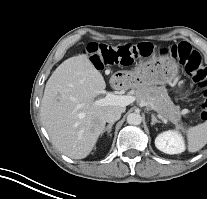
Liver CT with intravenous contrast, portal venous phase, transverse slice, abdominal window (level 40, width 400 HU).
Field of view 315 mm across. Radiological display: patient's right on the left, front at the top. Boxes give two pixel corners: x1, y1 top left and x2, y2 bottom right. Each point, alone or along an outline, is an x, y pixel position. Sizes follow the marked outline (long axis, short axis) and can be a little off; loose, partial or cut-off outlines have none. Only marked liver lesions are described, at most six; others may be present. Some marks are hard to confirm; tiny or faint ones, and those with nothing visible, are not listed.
FINDINGS: This slice shows three marked liver lesions. (1) Hypoattenuating focal lesion, 22 by 15 mm, in the right liver lobe, within x1=91 y1=118 x2=100 y2=131. (2) Hypoattenuating lesion, in the right lobe, at (58, 94). (3) Hypoattenuating focal lesion in the right liver lobe, at (58, 100). Lesion 1 is hypoattenuating to the liver parenchyma by about 25 HU (85 versus 110 HU).
Conclusion: Three liver lesions in the right lobe, the largest 2.2 cm on this slice. All are hypoattenuating to the liver.